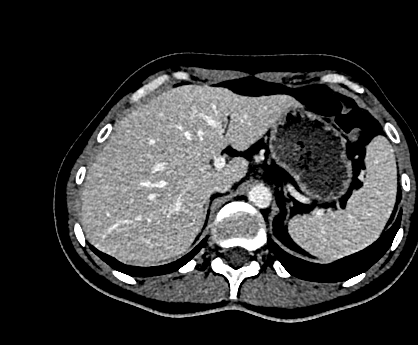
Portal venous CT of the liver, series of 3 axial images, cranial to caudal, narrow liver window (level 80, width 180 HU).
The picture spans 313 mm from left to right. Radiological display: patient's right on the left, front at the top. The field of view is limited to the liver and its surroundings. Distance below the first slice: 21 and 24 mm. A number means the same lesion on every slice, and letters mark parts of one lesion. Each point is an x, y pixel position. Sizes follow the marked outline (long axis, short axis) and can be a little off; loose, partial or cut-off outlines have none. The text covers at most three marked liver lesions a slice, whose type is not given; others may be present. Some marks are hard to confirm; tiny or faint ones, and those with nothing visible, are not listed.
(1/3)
No marked lesion here. Liver attenuation is about 100 HU.
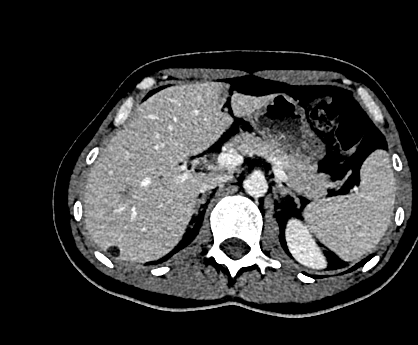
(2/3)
Two marked liver lesions are seen on this slice. (1) 10 by 10 mm rounded hypoattenuating focal lesion in the right lobe, at (126, 193). (2) 10 by 9 mm round hypoattenuating lesion in the right lobe, posteriorly, at (113, 252). Lesion 1 measures about 70 HU against about 100 HU in the liver around it.
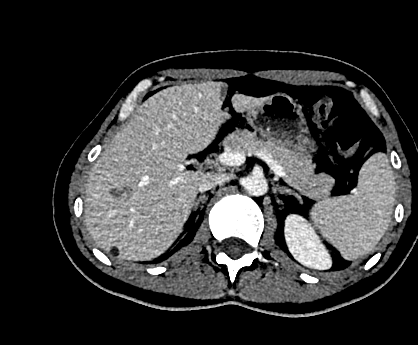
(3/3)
This slice shows two marked liver lesions. (1) 17 by 10 mm ovoid hypoattenuating lesion in the right lobe, at (126, 191). (2) Hypoattenuating lesion, 8 mm, in the right liver lobe, toward the back, at (114, 251). Lesion 1 is hypoattenuating to the liver parenchyma by about 30 HU (70 versus 100 HU).
Conclusion: These slices show two marked liver lesions in the right lobe. The largest is 1.7 x 1.1 x 1.3 cm in extent (transverse x anteroposterior x craniocaudal), about 0.98 mL.